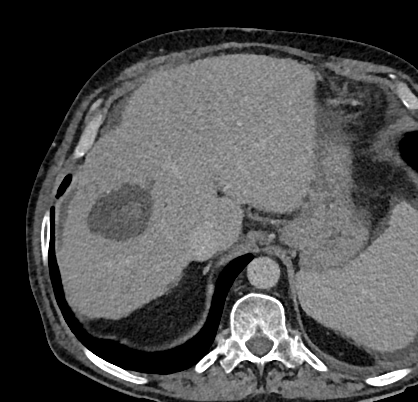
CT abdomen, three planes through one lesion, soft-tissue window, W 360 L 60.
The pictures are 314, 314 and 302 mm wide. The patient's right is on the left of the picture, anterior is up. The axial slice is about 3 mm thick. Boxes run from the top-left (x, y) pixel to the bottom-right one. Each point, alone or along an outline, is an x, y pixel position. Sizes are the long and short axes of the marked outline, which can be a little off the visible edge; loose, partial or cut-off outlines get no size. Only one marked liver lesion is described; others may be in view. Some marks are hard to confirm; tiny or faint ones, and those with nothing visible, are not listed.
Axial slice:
This slice shows a hypoattenuating focal lesion in the right lobe, about 5.3 x 4.0 cm. It measures about 10 HU against about 65 HU in the liver around it. Its margin is well defined. It lies within (88, 183) to (152, 240).
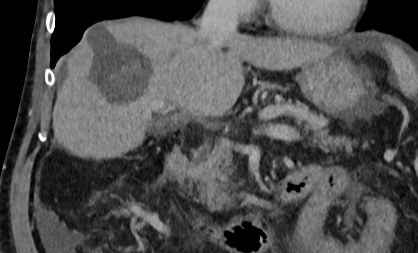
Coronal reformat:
6.3 x 4.4 cm. Position: (87, 25) to (152, 104).
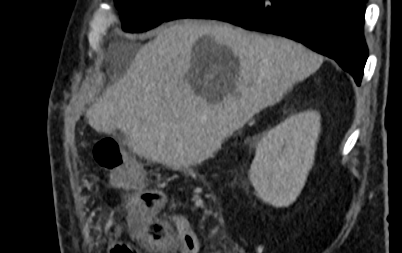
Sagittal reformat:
5.2 x 4.2 cm. Its bounding box is (185, 36) to (239, 104).
Summary: The lesion is 5.0 x 4.3 x 6.2 cm in extent (transverse x anteroposterior x craniocaudal), about 53 mL.